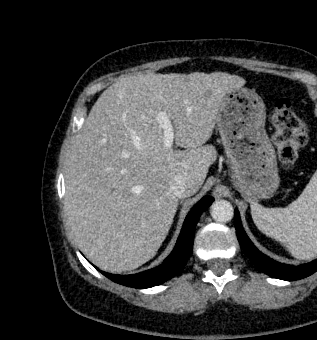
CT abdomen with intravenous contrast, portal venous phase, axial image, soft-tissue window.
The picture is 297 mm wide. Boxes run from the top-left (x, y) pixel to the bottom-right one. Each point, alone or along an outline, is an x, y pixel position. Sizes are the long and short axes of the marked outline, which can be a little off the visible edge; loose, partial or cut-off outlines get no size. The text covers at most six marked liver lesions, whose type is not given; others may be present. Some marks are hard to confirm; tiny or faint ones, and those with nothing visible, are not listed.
- Findings: This slice shows a hypoattenuating focal lesion in the left hepatic lobe, about 9 mm.
- Position: It lies within (203, 90) to (211, 98).
- Impression: Hypoattenuating focal lesion in the left hepatic lobe, up to 9 mm here.